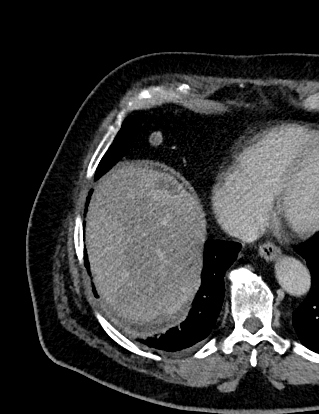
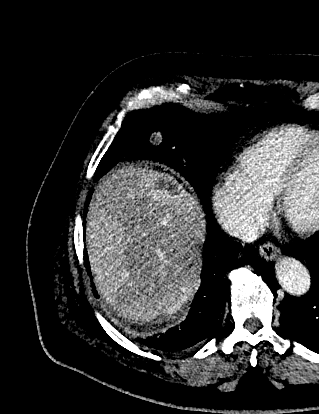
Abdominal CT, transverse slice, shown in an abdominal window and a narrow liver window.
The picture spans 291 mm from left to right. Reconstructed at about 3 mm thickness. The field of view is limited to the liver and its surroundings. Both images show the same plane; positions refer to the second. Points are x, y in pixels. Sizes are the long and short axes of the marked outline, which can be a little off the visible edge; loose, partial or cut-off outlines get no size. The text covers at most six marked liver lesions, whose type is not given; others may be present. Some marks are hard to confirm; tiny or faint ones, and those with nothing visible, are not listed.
{"findings": "An ovoid hypoattenuating lesion is seen in the liver. This slice passes near its upper end.", "appearance": "Its attenuation is about 40 HU; the adjacent liver is about 75 HU.", "position": "(165, 183).", "impression": "Ovoid hypoattenuating lesion in the liver."}